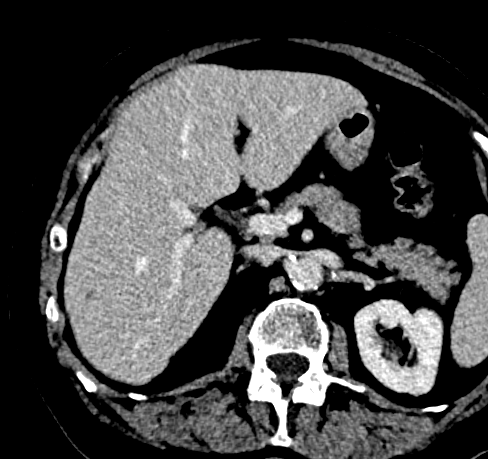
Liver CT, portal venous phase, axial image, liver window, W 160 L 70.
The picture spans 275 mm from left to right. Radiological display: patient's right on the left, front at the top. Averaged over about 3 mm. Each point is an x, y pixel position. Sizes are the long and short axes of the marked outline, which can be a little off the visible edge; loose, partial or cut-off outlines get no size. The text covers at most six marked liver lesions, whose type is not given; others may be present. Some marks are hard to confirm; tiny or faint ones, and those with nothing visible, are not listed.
Hypoattenuating lesion in the right hepatic lobe, about 0.6 cm. It is too small to characterize. Position: (89, 295).